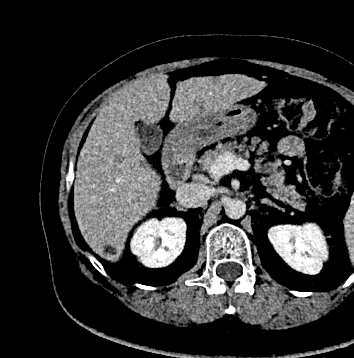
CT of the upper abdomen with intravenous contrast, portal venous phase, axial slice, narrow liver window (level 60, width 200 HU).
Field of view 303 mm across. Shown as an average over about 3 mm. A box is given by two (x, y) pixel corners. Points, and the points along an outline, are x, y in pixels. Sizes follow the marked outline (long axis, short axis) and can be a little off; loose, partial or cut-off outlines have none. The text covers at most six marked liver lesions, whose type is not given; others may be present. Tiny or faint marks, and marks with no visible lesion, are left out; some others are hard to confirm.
- Findings: A hypoattenuating lesion is seen in the right liver lobe, posteriorly; it measures about 1.2 x 0.9 cm on this slice.
- Appearance: It measures about 5 HU against about 75 HU in the liver around it. Its margin is well defined.
- Position: Its outline runs through (106, 245) (110, 245) (114, 247) (116, 252) (111, 255) (105, 254) (104, 247).
- Impression: Hypoattenuating lesion in the right liver lobe, 1.2 cm on this slice.